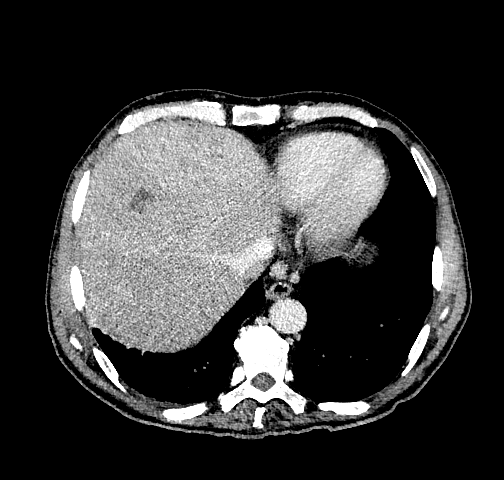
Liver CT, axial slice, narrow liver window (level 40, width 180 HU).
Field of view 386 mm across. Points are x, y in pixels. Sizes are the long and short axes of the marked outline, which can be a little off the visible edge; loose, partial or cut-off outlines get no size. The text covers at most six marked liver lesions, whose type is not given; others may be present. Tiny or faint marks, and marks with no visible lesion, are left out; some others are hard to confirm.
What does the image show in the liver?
A hypoattenuating focal lesion is seen mostly in the right hepatic lobe; it measures about 20 by 16 mm on this slice.
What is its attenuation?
It measures about 40 HU against about 70 HU in the liver around it.